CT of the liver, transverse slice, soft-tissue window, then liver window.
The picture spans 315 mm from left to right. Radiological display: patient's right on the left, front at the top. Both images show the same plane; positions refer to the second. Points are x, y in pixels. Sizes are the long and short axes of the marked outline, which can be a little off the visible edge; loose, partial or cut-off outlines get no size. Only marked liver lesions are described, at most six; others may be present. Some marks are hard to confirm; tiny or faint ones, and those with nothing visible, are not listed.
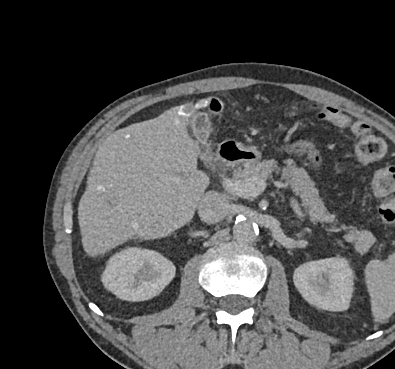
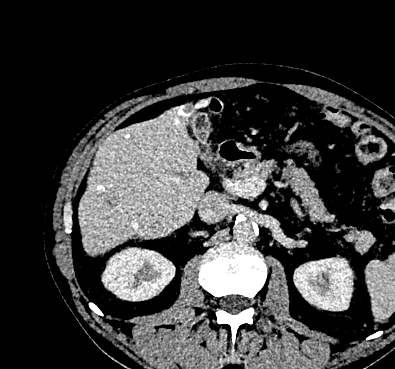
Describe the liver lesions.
A hypoattenuating lesion is seen in the right hepatic lobe; it measures about 0.4 cm on this slice. At this size it is too small to characterize.
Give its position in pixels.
Location on the image: (110, 201).